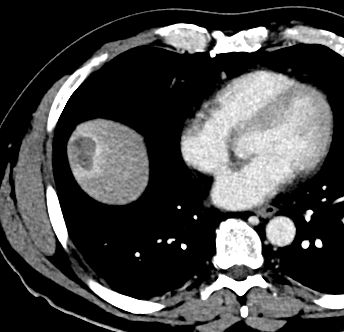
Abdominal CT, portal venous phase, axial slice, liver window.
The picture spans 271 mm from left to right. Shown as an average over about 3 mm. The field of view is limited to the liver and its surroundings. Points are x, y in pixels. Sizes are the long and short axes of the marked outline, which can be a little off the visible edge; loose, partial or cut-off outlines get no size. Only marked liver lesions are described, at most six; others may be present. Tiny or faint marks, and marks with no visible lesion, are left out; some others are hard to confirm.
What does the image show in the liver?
This slice shows a hypoattenuating, poorly enhancing lesion in the right liver lobe, about 2.6 x 2.0 cm.
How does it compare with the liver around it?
Its attenuation is about 60 HU; the adjacent liver is about 100 HU.